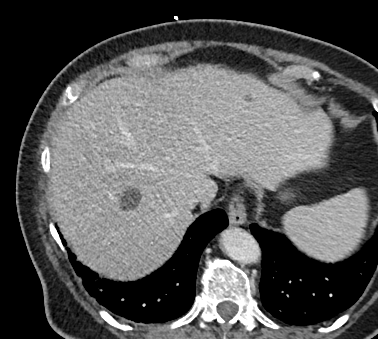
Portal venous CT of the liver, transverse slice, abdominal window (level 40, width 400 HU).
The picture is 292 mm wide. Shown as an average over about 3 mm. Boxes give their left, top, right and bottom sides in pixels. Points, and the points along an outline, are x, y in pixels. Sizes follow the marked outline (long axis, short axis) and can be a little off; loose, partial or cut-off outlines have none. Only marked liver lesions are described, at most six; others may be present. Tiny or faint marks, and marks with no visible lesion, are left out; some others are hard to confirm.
- Findings: Two marked liver lesions are seen on this slice. (1) Hypoattenuating lesion, 1.9 x 1.5 cm, in the right lobe, within left=120, top=188, right=141, bottom=209. (2) 0.6 cm hypoattenuating lesion in the left liver lobe, within left=244, top=95, right=251, bottom=101. Lesion 2 is too small to characterize.
- Appearance: Lesion 1 measures about 5 HU against about 90 HU in the liver around it. Its margin is well defined.
- Impression: Multiple liver lesions in both lobes, up to 1.9 cm here.